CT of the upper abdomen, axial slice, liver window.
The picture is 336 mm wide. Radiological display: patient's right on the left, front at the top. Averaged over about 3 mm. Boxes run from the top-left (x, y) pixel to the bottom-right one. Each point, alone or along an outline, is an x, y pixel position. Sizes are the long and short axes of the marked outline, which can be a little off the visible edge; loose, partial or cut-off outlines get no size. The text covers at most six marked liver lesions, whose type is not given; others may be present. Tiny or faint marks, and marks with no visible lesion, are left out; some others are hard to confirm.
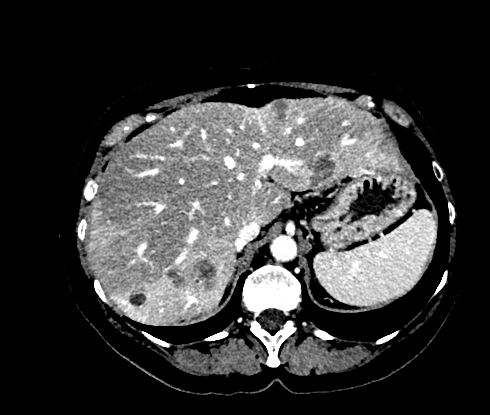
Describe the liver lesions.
Four focal liver lesions are marked on this slice. (1) Hypoattenuating mass, mostly in the right hepatic lobe, at (201, 273). (2) 15 by 14 mm hypoattenuating lesion in the left liver lobe, within (315, 156) to (334, 176). (3) Hypoattenuating focal lesion, 11 by 10 mm, in the right lobe, toward the back, within (130, 291) to (145, 305). (4) 12 by 10 mm hypoattenuating focal lesion in the left liver lobe, subcapsular, within (273, 101) to (286, 118).
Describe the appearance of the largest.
Lesion 1 measures about 80 HU against about 110 HU in the liver around it. It is heterogeneous, ranging from about 50 to 105 HU.